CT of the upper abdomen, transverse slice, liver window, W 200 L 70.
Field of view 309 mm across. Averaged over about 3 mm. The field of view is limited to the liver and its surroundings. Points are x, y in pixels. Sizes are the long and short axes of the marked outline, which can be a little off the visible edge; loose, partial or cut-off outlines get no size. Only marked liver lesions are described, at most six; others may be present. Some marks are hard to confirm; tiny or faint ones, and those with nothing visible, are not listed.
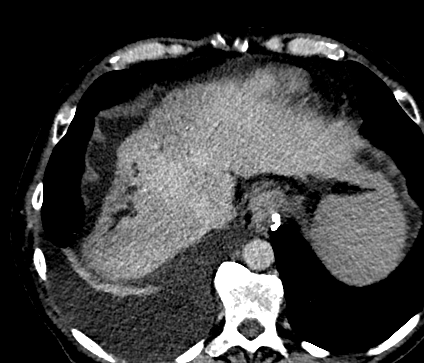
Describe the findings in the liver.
A hypoattenuating lesion is seen in the right hepatic lobe.
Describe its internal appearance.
Its attenuation is about 60 HU; the adjacent liver is about 85 HU. Its attenuation is heterogeneous, from about 5 to 95 HU.
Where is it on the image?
Location on the image: (131, 186).